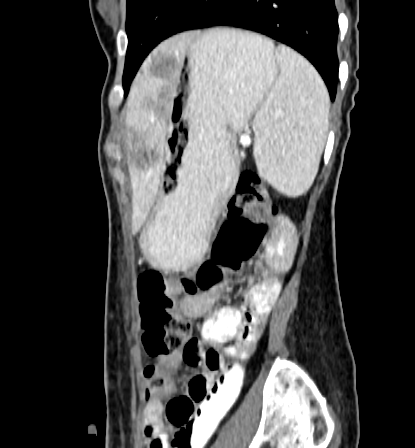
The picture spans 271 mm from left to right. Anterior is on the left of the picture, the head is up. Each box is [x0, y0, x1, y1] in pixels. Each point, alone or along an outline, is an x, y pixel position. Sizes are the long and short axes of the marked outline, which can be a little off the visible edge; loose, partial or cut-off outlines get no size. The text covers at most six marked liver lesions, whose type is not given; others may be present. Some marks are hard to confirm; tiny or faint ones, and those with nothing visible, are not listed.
Liver CT with intravenous contrast, portal venous phase, sagittal reconstruction, soft-tissue window, W 350 L 50.
Two marked liver lesions are seen on this plane. (1) Hypoattenuating lesion, 44 by 19 mm overall, in the left liver lobe, abutting the liver capsule, outline 159,51 173,55 178,64 172,80 173,96 165,116 161,119 142,107 143,99 155,99 160,87 165,84 164,79 150,73 151,55 160,57. (2) Oval hypoattenuating mass, 31 by 20 mm, in the left lobe, within [124, 126, 159, 169]. Lesion 1 is hypoattenuating to the liver parenchyma by about 55 HU (85 versus 140 HU). Its outline is notched, as when neighboring lesions touch.